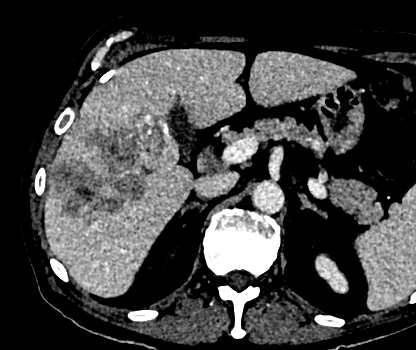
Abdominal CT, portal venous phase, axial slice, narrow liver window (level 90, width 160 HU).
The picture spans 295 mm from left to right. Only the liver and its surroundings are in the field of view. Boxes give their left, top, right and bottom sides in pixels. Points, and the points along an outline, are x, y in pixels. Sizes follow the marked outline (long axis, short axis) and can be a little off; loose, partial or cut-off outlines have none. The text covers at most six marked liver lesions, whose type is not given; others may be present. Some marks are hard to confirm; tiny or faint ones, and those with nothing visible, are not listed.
{"findings": "Hypoattenuating lesion mostly in the right hepatic lobe, about 9.4 x 5.8 cm.", "appearance": "Its attenuation is about 80 HU; the adjacent liver is about 105 HU. It enhances unevenly, from about 55 to 110 HU.", "position": "Its outline runs through (155, 120) (164, 125) (166, 146) (152, 163) (143, 194) (116, 211) (96, 213) (90, 221) (66, 213) (64, 198) (51, 180) (53, 168) (61, 162) (88, 158) (91, 150) (84, 140) (95, 128).", "impression": "Hypoattenuating lesion mostly in the right hepatic lobe, up to 9.4 cm here."}